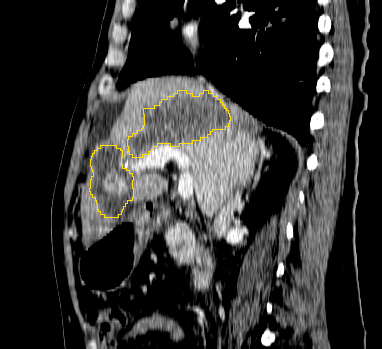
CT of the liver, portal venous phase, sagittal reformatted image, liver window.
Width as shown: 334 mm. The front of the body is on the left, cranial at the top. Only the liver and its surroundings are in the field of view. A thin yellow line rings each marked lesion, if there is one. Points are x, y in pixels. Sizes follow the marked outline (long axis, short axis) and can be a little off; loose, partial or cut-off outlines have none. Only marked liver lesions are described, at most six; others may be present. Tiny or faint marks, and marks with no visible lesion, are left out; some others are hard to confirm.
One marked liver lesion appears as two separate parts on this plane. (1a) Lobulated hypoattenuating, poorly enhancing part, 93 x 46 mm overall, in the liver, at (180, 119). (1b) 63 x 37 mm hypoattenuating part in the left liver lobe, at (111, 185). Part 1a is hypoattenuating to the liver parenchyma by about 35 HU (50 versus 85 HU). It may consist of adjoining lesions.